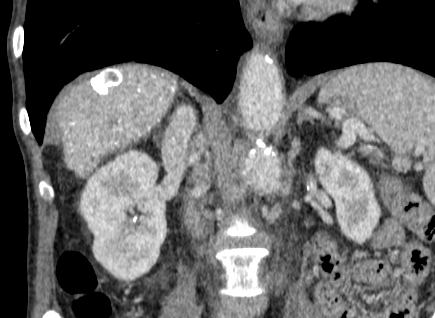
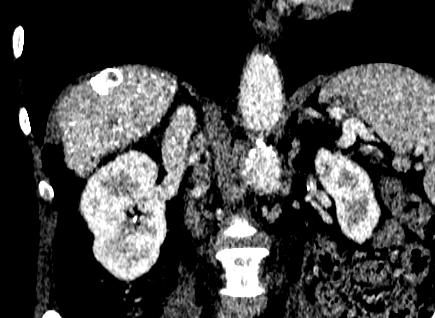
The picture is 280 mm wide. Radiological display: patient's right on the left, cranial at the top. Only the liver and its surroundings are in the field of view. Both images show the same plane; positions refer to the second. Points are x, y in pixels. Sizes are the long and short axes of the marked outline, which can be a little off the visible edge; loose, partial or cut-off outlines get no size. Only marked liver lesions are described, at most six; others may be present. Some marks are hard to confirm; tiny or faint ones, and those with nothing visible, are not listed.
Portal venous abdominal CT, coronal reconstruction, shown in an abdominal window and a narrow liver window.
{"findings": "Ovoid markedly hyperattenuating lesion in the right hepatic lobe, abutting the liver capsule, about 19 x 14 mm.", "appearance": "It contains markedly hyperattenuating material (over 500 HU).", "impression": "Ovoid markedly hyperattenuating lesion in the right hepatic lobe, up to 1.9 cm here."}